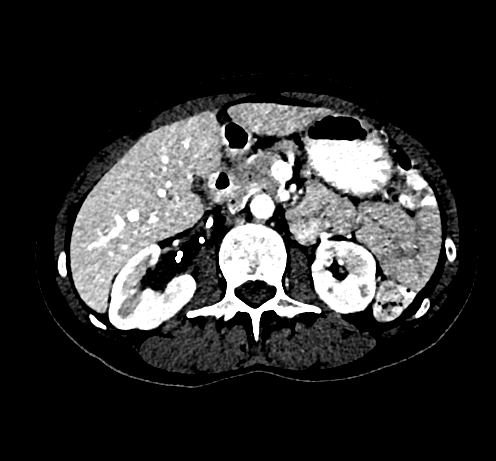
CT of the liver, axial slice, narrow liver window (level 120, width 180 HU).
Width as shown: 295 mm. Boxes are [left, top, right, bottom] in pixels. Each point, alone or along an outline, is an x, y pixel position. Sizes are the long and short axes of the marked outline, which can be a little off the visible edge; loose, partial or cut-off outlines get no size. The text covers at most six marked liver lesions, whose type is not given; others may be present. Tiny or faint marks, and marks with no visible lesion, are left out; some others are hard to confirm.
On this image: No focal liver lesion is marked on this slice. Liver attenuation is about 160 HU.